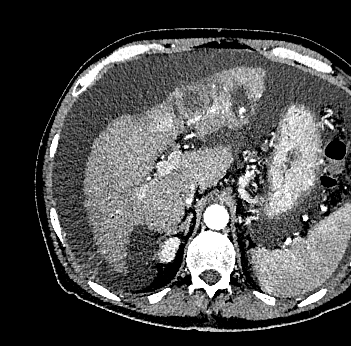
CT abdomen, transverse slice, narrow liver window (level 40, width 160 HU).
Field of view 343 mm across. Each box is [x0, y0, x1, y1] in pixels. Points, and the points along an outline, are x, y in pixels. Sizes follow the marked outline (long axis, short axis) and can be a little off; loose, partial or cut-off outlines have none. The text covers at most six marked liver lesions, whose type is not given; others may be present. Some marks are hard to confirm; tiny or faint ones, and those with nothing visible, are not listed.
At least two marked liver lesions are seen on this slice. (1) Hypoattenuating lesion, 30 by 24 mm, in the left lobe, within [182, 90, 212, 114]. (2) 30 by 19 mm oval heterogeneous focal lesion in the left hepatic lobe, within [229, 85, 250, 113]. Lesion 1's attenuation is about 30 HU; the adjacent liver is about 50 HU.